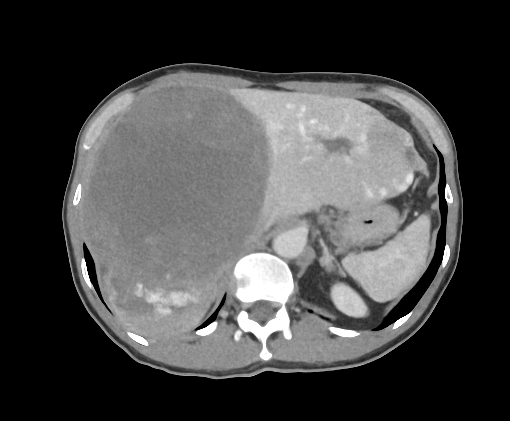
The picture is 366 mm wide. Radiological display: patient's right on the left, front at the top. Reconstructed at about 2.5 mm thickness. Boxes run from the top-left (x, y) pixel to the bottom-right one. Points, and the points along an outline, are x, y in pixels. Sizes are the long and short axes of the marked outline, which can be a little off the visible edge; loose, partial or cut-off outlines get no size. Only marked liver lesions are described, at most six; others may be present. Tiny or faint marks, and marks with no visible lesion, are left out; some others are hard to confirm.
Portal venous CT of the liver, axial slice, abdominal window (level 40, width 400 HU).
{"findings": "There are four marked areas on this slice; they are parts of three liver lesions. (1) 16.8 x 12.5 cm oval poorly enhancing, hypoattenuating lesion in the liver, within (83, 86) to (269, 312). (2a) Hypoattenuating part, in the left liver lobe, at (381, 137). (3) Hypoattenuating lesion, in the left liver lobe, at (333, 146). (2b) 0.7 cm hypoattenuating part in the left liver lobe, within (405, 150) to (413, 159).", "appearance": "Lesion 1's attenuation is about 40 HU; the adjacent liver is about 80 HU.", "impression": "Multiple liver lesions in both lobes, up to 16.8 cm here. All are hypoattenuating to the liver."}